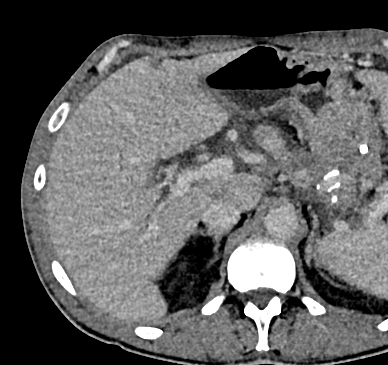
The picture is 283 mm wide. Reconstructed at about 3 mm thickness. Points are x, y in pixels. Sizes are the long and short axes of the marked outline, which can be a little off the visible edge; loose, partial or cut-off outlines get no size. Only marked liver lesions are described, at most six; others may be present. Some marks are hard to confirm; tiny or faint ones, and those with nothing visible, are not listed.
Liver CT, transverse slice, liver window, W 200 L 70.
Description: There is a hypoattenuating focal lesion in the liver, measuring about 0.7 cm. At this size it is too small to characterize. Location on the image: (155, 62).
Summary: Hypoattenuating focal lesion in the liver, 7 mm on this slice.